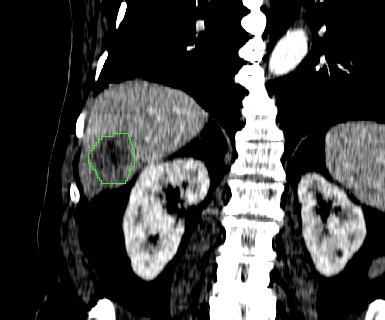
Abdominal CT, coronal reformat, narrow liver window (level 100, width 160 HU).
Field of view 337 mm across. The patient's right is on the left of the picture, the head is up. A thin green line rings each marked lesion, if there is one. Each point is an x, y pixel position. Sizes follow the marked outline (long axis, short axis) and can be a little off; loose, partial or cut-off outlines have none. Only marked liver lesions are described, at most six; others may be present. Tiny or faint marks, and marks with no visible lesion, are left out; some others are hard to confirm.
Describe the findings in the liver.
A hypoattenuating lesion is seen in the right liver lobe; it measures about 47 x 38 mm on this plane.
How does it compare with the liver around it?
Its attenuation is about 60 HU; the adjacent liver is about 100 HU. Its attenuation is heterogeneous, from about 25 to 85 HU.